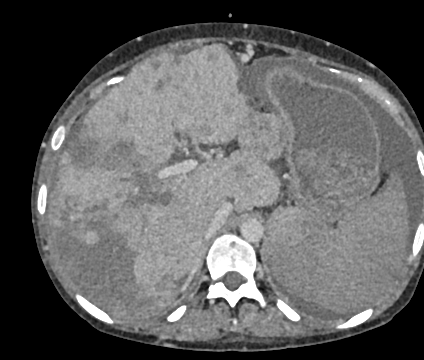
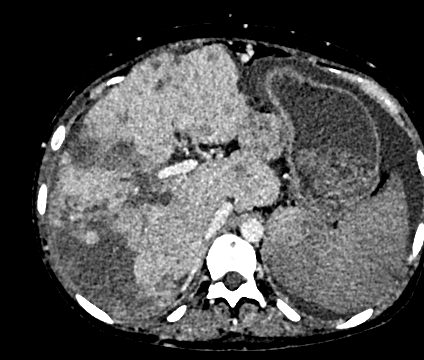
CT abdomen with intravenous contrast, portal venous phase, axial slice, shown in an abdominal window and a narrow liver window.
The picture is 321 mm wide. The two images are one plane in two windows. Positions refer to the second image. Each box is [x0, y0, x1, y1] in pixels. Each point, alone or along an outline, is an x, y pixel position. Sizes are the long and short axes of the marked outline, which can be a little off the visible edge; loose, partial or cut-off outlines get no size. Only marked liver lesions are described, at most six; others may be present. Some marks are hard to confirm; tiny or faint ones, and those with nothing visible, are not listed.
{"findings": "There are six marked areas on this slice; they are parts of two liver lesions. (1a) Large hypoattenuating part in the right hepatic lobe, at (101, 257). (1b) Hypoattenuating part in the right hepatic lobe, posteriorly, at (166, 283). (1c) Hypoattenuating, poorly enhancing part, 1.6 x 0.8 cm, in the liver, within [155, 76, 172, 91]. (1d) Hypoattenuating part in the left liver lobe, at (202, 131). (1e) 0.7 cm hypoattenuating part in the liver, within [151, 60, 159, 68]. (2) Hypoattenuating lesion, 0.6 cm, in the left hepatic lobe, within [210, 53, 217, 59]. Lesion 2 is too small to characterize.", "appearance": "Part 1a is hypoattenuating to the liver parenchyma by about 45 HU (50 versus 95 HU). It is partially enhancing, ranging from about 30 to 85 HU. It could be a cluster of lesions or two adjacent lesions that have merged.", "impression": "Multiple liver lesions in both lobes. All are hypoattenuating to the liver."}